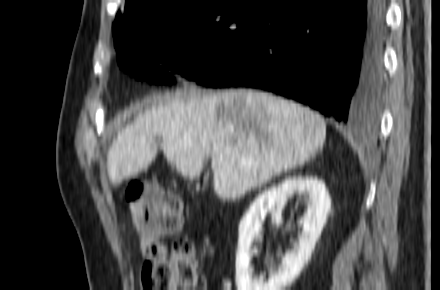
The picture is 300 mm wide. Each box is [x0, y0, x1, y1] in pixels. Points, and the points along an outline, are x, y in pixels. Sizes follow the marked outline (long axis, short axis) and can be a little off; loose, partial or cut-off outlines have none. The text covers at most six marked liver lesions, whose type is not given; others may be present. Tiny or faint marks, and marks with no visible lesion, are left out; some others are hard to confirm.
CT abdomen, sagittal reconstruction, soft-tissue window.
FINDINGS: There is a hypoattenuating lesion in the right hepatic lobe, measuring about 4.6 x 3.8 cm. Its attenuation is about 80 HU; the adjacent liver is about 120 HU. It is heterogeneous, ranging from about 50 to 125 HU. Its outline runs through 233,95 252,95 252,98 258,99 259,103 265,103 266,109 269,110 272,117 272,142 270,146 251,146 250,149 236,149 235,146 227,146 225,132 221,125 217,124 215,106 217,103 221,103 222,99 232,99.
IMPRESSION: Hypoattenuating lesion, 4.6 cm, in the right hepatic lobe.